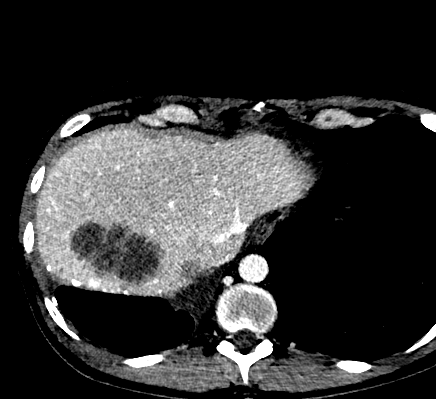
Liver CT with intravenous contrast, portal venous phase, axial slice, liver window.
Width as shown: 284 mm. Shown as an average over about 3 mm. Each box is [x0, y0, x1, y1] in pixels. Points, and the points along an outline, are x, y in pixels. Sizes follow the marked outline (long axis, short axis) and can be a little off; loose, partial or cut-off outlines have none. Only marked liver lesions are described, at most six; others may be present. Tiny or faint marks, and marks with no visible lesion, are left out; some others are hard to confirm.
Description: Two focal liver lesions are marked on this slice. (1) 61 x 36 mm ovoid hypoattenuating, poorly enhancing lesion in the right lobe, outline 90,222 105,227 120,225 155,243 161,251 159,268 156,274 142,282 130,285 125,285 111,276 102,276 97,274 84,259 78,257 72,248 72,236 74,232 79,227. (2) Round hypoattenuating lesion, 10 x 9 mm, in the liver, outline 189,263 192,263 197,267 196,273 191,277 186,276 183,272 183,267. Lesion 1 is hypoattenuating to the liver parenchyma by about 70 HU (50 versus 120 HU).
Impression: Two liver lesions, the largest 6.1 cm on this slice.